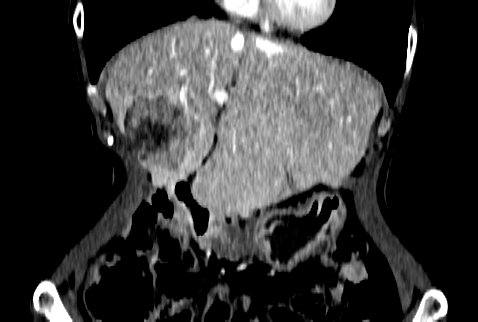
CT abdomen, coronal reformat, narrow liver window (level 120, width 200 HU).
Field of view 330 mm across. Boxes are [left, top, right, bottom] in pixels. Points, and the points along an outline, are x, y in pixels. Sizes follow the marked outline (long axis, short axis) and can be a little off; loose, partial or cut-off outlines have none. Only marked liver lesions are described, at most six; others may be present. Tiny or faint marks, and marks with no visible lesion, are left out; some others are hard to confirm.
Rounded hypoattenuating mass mainly in the right lobe, about 56 x 47 mm. It measures about 95 HU against about 140 HU in the liver around it. It is heterogeneous, ranging from about 40 to 130 HU. Position: [123, 96, 199, 170].